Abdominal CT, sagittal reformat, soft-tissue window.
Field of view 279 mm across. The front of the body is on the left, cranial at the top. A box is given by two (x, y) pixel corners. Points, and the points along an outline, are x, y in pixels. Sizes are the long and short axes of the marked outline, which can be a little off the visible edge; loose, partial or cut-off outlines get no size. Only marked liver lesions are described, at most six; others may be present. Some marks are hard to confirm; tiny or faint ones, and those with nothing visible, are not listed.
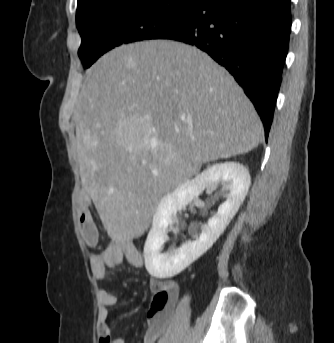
{"findings": "Two focal liver lesions are marked on this plane. (1) Rounded hyperattenuating mass, 3.0 x 2.6 cm, in the right hepatic lobe, within (117, 117)-(148, 148). (2) 0.9 cm hyperattenuating lesion in the liver, within (126, 57)-(135, 67). Lesion 2 is too small to characterize.", "appearance": "Lesion 1 is hyperattenuating to the liver parenchyma by about 20 HU (90 versus 70 HU).", "impression": "Multiple liver lesions, up to 3.0 cm here."}